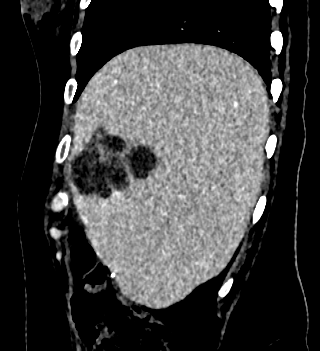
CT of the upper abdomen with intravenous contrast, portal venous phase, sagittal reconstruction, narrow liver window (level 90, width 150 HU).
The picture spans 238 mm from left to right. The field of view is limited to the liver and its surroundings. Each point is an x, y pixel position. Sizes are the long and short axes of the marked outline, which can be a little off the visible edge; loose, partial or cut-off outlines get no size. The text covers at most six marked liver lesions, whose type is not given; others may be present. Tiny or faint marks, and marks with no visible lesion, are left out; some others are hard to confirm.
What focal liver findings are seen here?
There is a hypoattenuating mass in the right liver lobe, measuring about 64 by 50 mm.
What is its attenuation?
It is hypoattenuating to the liver parenchyma by about 75 HU (35 versus 110 HU). It enhances only in part, measuring from about 15 to 75 HU. It is well circumscribed.